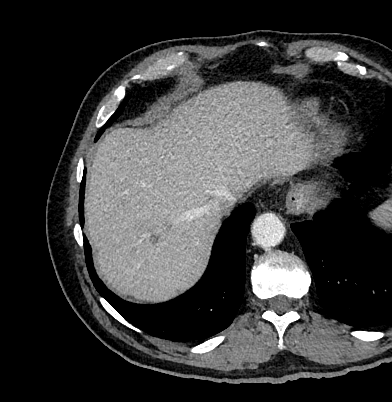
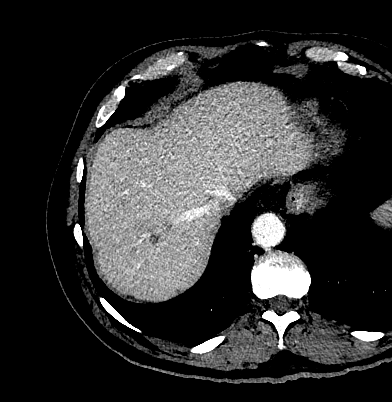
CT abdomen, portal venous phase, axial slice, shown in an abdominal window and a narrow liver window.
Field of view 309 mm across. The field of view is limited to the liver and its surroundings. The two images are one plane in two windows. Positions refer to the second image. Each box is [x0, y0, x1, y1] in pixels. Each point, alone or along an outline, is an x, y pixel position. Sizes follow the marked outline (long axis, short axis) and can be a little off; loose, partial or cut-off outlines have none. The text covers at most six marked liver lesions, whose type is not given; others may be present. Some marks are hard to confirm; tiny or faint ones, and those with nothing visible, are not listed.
Description: Round poorly enhancing, hypoattenuating lesion in the right hepatic lobe. It is larger on the slices above. It measures about 50 HU against about 105 HU in the liver around it. Location on the image: (154, 238).
Conclusion: Round poorly enhancing, hypoattenuating lesion in the right hepatic lobe.